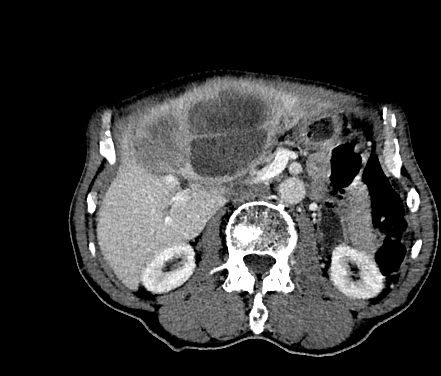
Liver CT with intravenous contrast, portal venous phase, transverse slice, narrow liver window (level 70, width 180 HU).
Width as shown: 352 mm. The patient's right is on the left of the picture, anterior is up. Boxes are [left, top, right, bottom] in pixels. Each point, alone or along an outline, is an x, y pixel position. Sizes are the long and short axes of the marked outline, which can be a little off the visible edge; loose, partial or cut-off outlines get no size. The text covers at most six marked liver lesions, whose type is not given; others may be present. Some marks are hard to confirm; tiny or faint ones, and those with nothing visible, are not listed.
On this image: This slice shows a poorly enhancing, hypoattenuating mass lesion in the liver, about 116 by 65 mm. Its attenuation is about 45 HU; the adjacent liver is about 85 HU. Its bounding box is [129, 88, 268, 179].
Conclusion: Poorly enhancing, hypoattenuating mass lesion in the liver, up to 11.6 cm here.